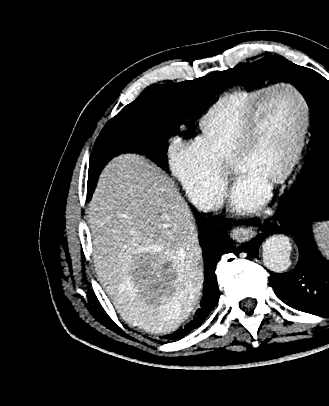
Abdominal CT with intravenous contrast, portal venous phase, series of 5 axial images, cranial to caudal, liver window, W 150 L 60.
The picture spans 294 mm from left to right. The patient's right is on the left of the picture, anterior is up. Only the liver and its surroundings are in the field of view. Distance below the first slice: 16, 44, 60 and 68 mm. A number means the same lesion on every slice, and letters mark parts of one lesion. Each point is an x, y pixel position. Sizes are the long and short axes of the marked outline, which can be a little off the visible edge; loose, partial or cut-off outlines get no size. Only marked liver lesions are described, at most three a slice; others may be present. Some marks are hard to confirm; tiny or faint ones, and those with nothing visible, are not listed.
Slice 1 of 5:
(1) There is a hypoattenuating lesion in the right hepatic lobe, posteriorly. It is larger on the slices below. It is hypoattenuating to the liver parenchyma by about 25 HU (75 versus 100 HU). Location on the image: (155, 278).
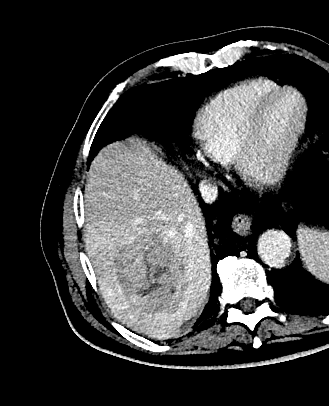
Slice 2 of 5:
(1) There is a hypoattenuating mass lesion in the right hepatic lobe, measuring about 75 x 64 mm. It measures about 75 HU against about 95 HU in the liver around it.
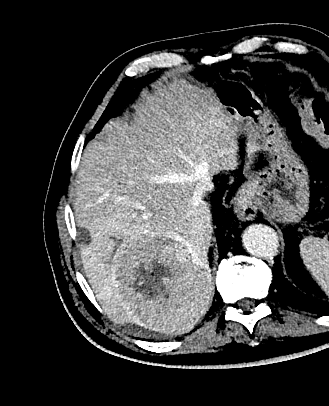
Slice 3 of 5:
This slice shows two marked liver lesions. (1) 94 x 72 mm oval mildly hypoattenuating lesion in the right hepatic lobe, at (165, 290). (2) 16 x 14 mm hypoattenuating, poorly enhancing lesion in the right lobe, at (83, 237). Lesion 1 is hypoattenuating to the liver parenchyma by about 10 HU (80 versus 90 HU).
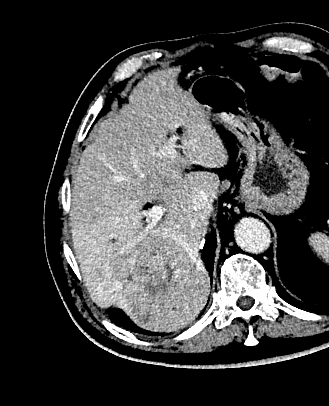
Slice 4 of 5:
(1) Rounded mildly hypoattenuating mass lesion in the right hepatic lobe, about 90 x 79 mm. It measures about 80 HU against about 95 HU in the liver around it.
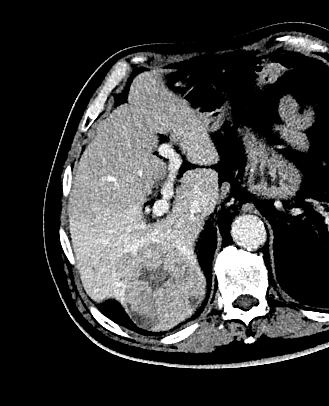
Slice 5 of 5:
(1) This slice shows a round hypoattenuating mass lesion in the right lobe, subcapsular, about 82 x 78 mm. It measures about 80 HU against about 100 HU in the liver around it.
Impression: Two liver lesions are marked in the scan in the right lobe. The largest is 8.9 x 9.1 x 9.4 cm in extent (transverse x anteroposterior x craniocaudal), about 350 mL.